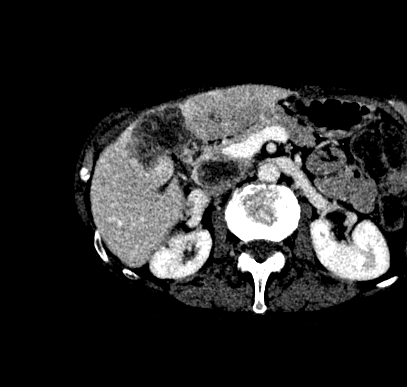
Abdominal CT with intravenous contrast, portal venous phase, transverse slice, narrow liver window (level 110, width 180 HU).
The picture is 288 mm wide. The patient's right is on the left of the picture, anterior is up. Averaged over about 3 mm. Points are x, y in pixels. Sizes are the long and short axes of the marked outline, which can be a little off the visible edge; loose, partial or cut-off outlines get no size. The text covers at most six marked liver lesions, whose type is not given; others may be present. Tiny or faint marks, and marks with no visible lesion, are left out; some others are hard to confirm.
FINDINGS: Hypoattenuating lesion mainly in the right lobe, about 4.8 x 4.0 cm. It is hypoattenuating to the liver parenchyma by about 75 HU (55 versus 130 HU). It enhances only in part, measuring from about 25 to 90 HU.
Impression: Hypoattenuating lesion, 4.8 cm, mainly in the right lobe.